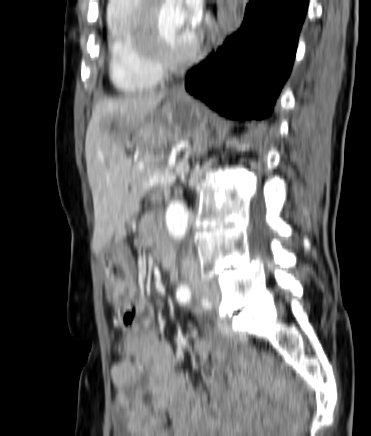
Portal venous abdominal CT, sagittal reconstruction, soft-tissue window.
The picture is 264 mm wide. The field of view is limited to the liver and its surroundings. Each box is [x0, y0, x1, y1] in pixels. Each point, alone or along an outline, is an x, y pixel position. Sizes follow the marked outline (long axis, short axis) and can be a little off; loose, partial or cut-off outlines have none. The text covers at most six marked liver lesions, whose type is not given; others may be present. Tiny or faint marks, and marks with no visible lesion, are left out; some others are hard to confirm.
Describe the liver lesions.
A hypoattenuating focal lesion is seen in the left lobe.
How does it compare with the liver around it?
It is hypoattenuating to the liver parenchyma by about 45 HU (75 versus 120 HU). It enhances unevenly, from about 40 to 95 HU.
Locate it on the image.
Position: (119, 131).